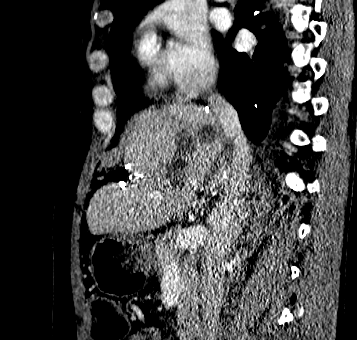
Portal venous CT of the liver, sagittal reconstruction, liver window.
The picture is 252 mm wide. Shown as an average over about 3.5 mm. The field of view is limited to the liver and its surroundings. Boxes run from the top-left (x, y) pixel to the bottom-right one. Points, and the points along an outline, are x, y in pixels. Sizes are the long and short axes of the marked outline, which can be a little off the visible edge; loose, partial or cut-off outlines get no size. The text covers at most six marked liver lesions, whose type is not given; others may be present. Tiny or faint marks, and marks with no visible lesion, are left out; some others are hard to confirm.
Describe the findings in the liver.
This plane shows a hypoattenuating, poorly enhancing mass in the liver, about 53 x 20 mm overall.
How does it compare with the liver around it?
Its attenuation is about 50 HU; the adjacent liver is about 90 HU. It may consist of adjoining lesions.
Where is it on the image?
Its edge follows 207,123 215,126 218,130 217,137 209,144 201,144 200,142 196,143 193,151 185,157 188,174 185,185 180,189 173,188 167,176 167,165 172,157 176,155 176,133 181,129 186,129 192,133 200,126 206,125.